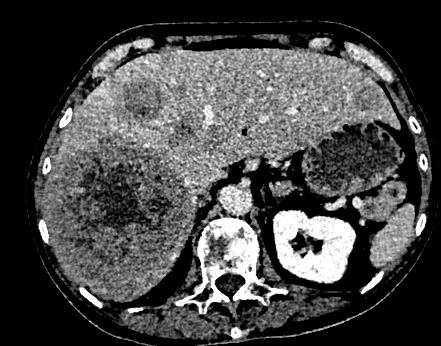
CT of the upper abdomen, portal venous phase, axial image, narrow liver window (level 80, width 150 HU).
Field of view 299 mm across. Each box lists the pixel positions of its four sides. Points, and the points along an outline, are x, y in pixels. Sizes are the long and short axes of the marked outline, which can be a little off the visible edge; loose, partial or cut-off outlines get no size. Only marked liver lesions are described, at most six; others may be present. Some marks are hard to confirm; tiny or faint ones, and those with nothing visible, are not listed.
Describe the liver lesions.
There are at least five marked areas on this slice; they are parts of at least three liver lesions. (1a) Large hypoattenuating part mostly in the right hepatic lobe, at (119, 207). (1b) 34 x 31 mm round hypoattenuating part in the liver, outline (127, 82) (154, 82) (158, 84) (163, 93) (164, 101) (162, 108) (156, 117) (149, 120) (140, 121) (118, 115) (117, 107) (119, 90) (121, 85). (1c) Hypoattenuating part, 23 x 17 mm, in the liver, outline (181, 117) (189, 117) (194, 120) (198, 125) (198, 129) (195, 137) (192, 140) (176, 145) (172, 144) (169, 141) (169, 137) (173, 132) (177, 121). (2) Faintly hypoattenuating lesion, 20 x 17 mm, in the left hepatic lobe, outline (364, 86) (373, 87) (380, 94) (380, 105) (374, 110) (360, 109) (354, 102) (353, 98) (355, 92). (3) Hypoattenuating lesion, 13 x 11 mm, in the left lobe, outline (211, 130) (215, 130) (219, 135) (220, 145) (216, 148) (207, 146) (205, 142) (208, 133).
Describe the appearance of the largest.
Part 1a's attenuation is about 55 HU; the adjacent liver is about 80 HU. It enhances only in part, measuring from about 15 to 80 HU.